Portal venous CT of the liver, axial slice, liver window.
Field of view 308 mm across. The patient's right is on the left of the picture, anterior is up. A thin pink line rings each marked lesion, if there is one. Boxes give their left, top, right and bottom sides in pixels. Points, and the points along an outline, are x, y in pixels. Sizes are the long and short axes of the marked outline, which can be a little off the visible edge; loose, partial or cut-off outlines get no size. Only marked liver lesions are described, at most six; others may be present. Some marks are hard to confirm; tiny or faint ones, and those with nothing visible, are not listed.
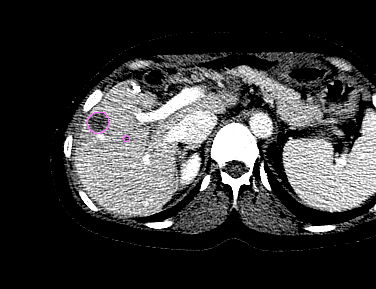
- Findings: This slice shows two marked liver lesions. (1) 17 by 16 mm rounded poorly enhancing, hypoattenuating lesion in the right hepatic lobe, at (98, 122). (2) 4 mm hypoattenuating lesion in the right hepatic lobe, at (126, 138). Lesion 2 is too small to characterize.
- Appearance: Lesion 1 is hypoattenuating to the liver parenchyma by about 60 HU (55 versus 115 HU). Its margin is well defined.
- Impression: Multiple liver lesions in the right lobe, up to 1.7 cm here.